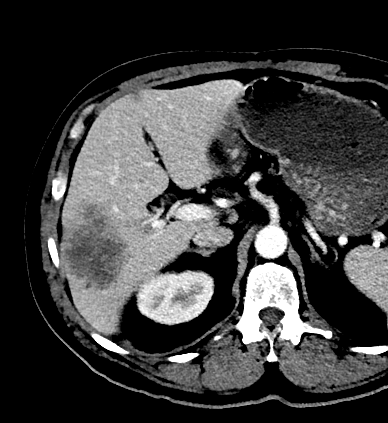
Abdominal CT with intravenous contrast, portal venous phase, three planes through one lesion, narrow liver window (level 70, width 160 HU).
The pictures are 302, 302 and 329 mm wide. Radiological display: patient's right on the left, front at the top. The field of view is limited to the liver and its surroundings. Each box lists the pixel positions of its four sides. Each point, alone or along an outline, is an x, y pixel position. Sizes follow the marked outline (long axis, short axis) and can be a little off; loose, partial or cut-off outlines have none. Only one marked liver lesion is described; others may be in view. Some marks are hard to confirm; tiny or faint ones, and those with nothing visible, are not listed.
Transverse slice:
This slice shows an oval hypoattenuating, poorly enhancing lesion in the right hepatic lobe, about 67 by 51 mm. It is hypoattenuating to the liver parenchyma by about 40 HU (55 versus 95 HU). Its edge follows (89, 204) (94, 204) (101, 208) (105, 216) (112, 224) (116, 233) (126, 245) (125, 250) (127, 258) (116, 280) (106, 288) (86, 287) (80, 279) (69, 273) (62, 257) (65, 238) (67, 234) (81, 222) (82, 210) (85, 206).
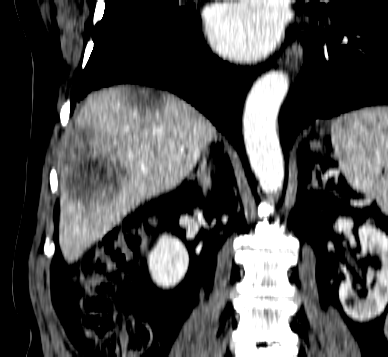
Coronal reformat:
67 by 53 mm. Its edge follows (81, 122) (90, 122) (103, 147) (116, 148) (128, 167) (129, 179) (126, 180) (119, 195) (116, 195) (112, 202) (85, 205) (84, 202) (76, 202) (75, 198) (66, 195) (63, 189) (63, 138) (72, 125) (80, 125).
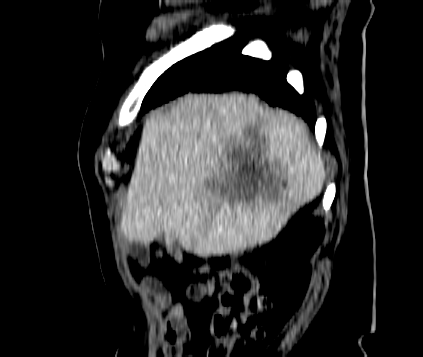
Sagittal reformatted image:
68 by 60 mm. Outline: (252, 122) (258, 122) (259, 128) (266, 135) (269, 157) (284, 167) (287, 186) (278, 202) (232, 205) (226, 198) (206, 189) (204, 180) (217, 173) (220, 161) (225, 157) (227, 142) (231, 138) (239, 138) (246, 125).
IMPRESSION: The lesion has a longest axial diameter of 67 mm over all slices, spans 65 mm from top to bottom and holds about 86 mL.